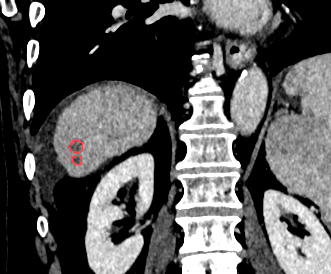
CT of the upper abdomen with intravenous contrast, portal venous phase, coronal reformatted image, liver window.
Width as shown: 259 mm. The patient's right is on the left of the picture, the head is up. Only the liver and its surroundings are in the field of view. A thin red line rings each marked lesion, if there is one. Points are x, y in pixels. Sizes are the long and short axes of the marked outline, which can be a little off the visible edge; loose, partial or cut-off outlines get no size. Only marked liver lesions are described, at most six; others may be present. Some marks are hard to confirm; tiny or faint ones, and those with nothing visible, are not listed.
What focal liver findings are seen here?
Two marked liver lesions are seen on this plane. (1) 1.0 x 0.8 cm round poorly enhancing, hypoattenuating focal lesion in the right liver lobe, at (76, 146). (2) Hypoattenuating lesion, 0.7 cm, in the right lobe, at (76, 159). At this size, lesion 2 is too small to characterize.
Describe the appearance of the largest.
Lesion 1 is hypoattenuating to the liver parenchyma by about 40 HU (55 versus 95 HU).